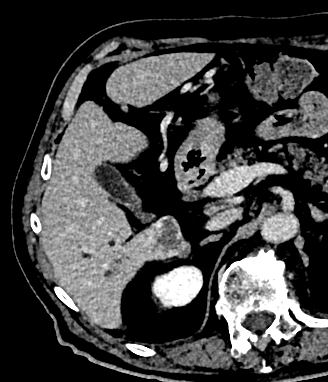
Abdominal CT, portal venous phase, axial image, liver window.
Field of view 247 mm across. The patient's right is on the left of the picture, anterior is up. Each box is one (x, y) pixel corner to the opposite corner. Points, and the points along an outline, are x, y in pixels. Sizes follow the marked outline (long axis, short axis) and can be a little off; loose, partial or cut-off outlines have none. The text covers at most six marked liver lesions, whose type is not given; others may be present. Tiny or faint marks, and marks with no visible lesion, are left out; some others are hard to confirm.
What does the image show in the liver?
This slice shows a hypoattenuating mass lesion in the right liver lobe, subcapsular. This slice passes near its lower end.
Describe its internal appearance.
It measures about 65 HU against about 100 HU in the liver around it. It shows heterogeneous contrast enhancement, from about 45 to 105 HU.
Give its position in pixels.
Location on the image: (168, 240).